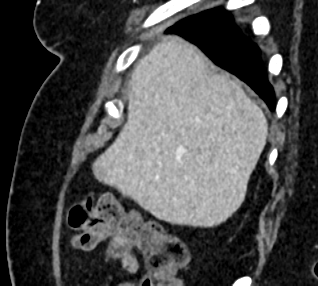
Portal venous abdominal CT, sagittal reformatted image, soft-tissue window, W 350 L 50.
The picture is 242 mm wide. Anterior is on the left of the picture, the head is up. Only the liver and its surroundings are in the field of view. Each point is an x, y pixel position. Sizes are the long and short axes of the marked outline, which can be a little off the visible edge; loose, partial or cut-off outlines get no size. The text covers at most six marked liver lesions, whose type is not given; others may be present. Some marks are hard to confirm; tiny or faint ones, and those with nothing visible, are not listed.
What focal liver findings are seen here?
A hypoattenuating lesion is seen in the right hepatic lobe, anteriorly, abutting the liver capsule; it measures about 9 x 7 mm on this plane.
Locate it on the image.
Location on the image: (99, 170).